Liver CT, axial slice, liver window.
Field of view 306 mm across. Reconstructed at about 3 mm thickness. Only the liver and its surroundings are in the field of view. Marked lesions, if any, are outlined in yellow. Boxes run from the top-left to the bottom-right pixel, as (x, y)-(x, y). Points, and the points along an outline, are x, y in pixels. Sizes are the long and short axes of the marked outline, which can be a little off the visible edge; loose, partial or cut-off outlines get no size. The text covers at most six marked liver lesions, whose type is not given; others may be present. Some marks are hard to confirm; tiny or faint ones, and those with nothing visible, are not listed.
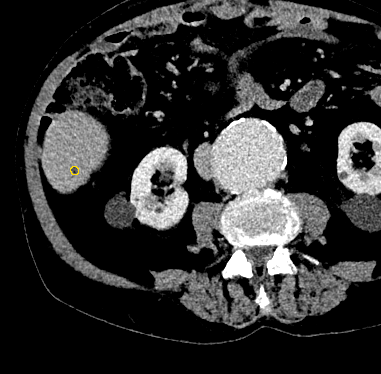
Findings: This slice shows a hypoattenuating focal lesion in the right liver lobe, about 6 mm. At this size it is too small to characterize.
Summary: Hypoattenuating focal lesion in the right liver lobe, 6 mm on this slice.